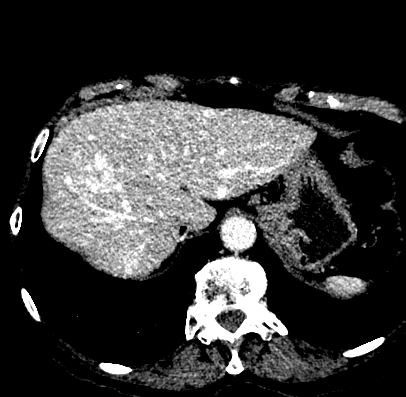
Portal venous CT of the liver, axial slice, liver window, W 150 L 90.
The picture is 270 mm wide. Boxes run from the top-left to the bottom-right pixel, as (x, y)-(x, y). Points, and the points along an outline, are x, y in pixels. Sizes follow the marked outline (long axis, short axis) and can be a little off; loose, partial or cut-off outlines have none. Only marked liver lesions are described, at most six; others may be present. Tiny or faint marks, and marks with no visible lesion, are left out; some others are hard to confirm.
Description: Hyperattenuating lesion in the right hepatic lobe. Its attenuation is about 150 HU; the adjacent liver is about 120 HU. It lies at (101, 177).
Summary: Hyperattenuating lesion in the right hepatic lobe on this slice.